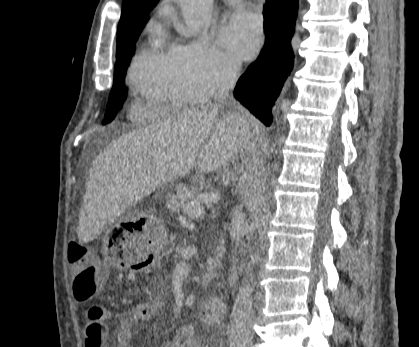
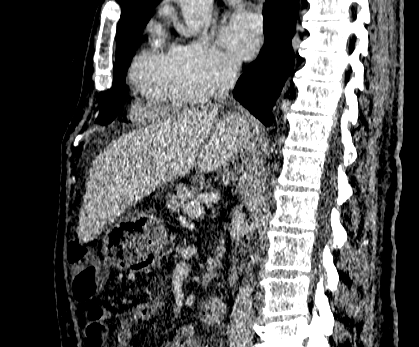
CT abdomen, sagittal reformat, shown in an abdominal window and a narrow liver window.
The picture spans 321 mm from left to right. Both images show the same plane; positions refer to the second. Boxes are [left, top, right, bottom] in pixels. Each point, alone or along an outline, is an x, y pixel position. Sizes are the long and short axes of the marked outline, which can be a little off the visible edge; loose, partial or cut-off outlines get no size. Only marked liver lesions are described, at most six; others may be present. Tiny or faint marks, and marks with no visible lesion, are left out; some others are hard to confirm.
No focal liver lesion is marked on this plane.